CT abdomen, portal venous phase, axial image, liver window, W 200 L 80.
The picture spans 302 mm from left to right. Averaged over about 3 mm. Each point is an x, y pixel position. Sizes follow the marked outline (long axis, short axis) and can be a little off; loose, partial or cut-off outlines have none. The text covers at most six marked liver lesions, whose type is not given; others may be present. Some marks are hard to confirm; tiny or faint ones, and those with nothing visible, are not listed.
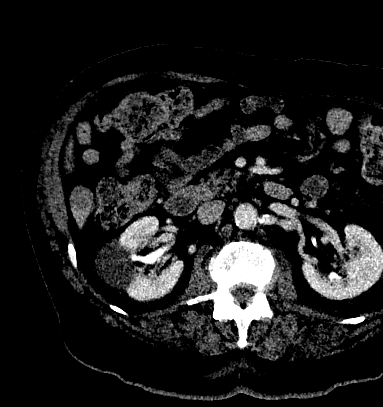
This slice shows a lesion in the right hepatic lobe. This slice passes near its lower end. Position: (80, 202).